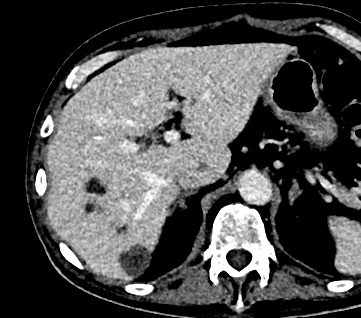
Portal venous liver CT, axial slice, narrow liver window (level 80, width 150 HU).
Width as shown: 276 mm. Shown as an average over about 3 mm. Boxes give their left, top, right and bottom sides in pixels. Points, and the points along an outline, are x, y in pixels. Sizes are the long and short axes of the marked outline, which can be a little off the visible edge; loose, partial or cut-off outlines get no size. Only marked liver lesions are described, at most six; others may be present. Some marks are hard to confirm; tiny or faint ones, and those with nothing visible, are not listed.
This slice shows five marked liver lesions. (1) 25 x 23 mm round poorly enhancing, hypoattenuating lesion in the right hepatic lobe, posteriorly, abutting the liver capsule, within left=118, top=245, right=150, bottom=275. (2) 17 x 12 mm ovoid hypoattenuating lesion in the right liver lobe, within left=85, top=178, right=105, bottom=194. (3) Hypoattenuating focal lesion in the right liver lobe, at (90, 207). This slice passes near its lower end. (4) 8 x 5 mm hypoattenuating focal lesion in the right lobe, toward the back, within left=117, top=226, right=126, bottom=232. (5) Hypoattenuating lesion in the liver, at (202, 166). It is larger on the slices below. Lesion 4 is too small to characterize. Lesion 1's attenuation is about 40 HU; the adjacent liver is about 105 HU.